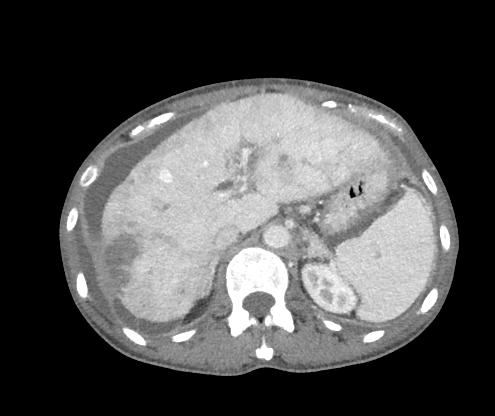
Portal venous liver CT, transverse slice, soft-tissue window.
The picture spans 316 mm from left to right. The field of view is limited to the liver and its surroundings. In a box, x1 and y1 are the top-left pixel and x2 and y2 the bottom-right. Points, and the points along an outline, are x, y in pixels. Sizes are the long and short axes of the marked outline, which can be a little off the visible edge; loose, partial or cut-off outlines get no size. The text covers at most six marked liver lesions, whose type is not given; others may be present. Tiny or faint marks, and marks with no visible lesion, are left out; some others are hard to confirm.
- Findings: This slice shows two marked liver lesions. (1) Lobulated hypoattenuating lesion, in the right liver lobe, at (118, 255). (2) Ovoid hypoattenuating focal lesion, 19 by 14 mm, in the liver, outline 282,154 286,155 294,163 293,178 288,183 282,182 278,178 274,168 278,157.
- Appearance: Lesion 1 measures about 65 HU against about 150 HU in the liver around it. It enhances unevenly, from about 40 to 115 HU. It may consist of adjoining lesions.
- Impression: Multiple liver lesions.